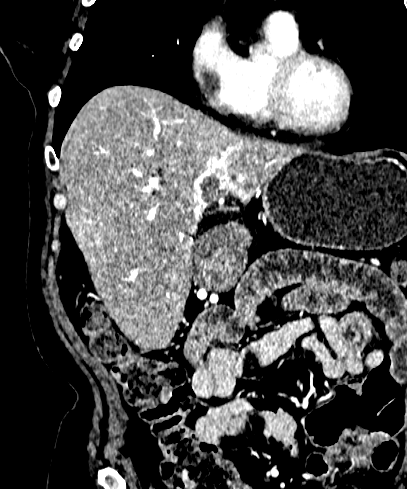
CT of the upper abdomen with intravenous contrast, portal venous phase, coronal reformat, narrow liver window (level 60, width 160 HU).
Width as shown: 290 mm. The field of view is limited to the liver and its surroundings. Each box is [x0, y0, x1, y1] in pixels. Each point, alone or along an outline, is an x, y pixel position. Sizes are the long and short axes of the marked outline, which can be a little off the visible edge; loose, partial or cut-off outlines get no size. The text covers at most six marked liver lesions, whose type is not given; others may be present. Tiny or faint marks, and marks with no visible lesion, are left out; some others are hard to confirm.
Description: A poorly enhancing, hypoattenuating lesion is seen in the liver; it measures about 1.3 x 1.0 cm on this plane. It is hypoattenuating to the liver parenchyma by about 55 HU (50 versus 105 HU). It lies within [202, 178, 217, 193].
Impression: Poorly enhancing, hypoattenuating lesion in the liver, 1.3 cm on this plane.